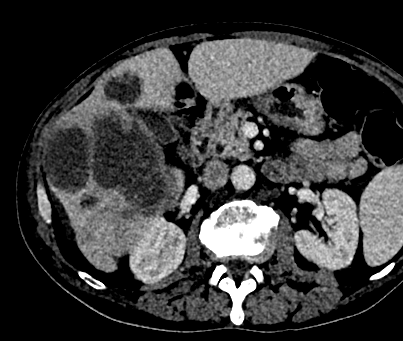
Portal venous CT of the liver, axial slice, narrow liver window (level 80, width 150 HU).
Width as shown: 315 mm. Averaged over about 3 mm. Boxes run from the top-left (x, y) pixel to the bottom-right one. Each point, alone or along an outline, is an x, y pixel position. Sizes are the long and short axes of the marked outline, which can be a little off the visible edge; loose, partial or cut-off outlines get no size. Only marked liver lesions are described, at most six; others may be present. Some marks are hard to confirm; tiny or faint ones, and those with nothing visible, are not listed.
- Findings: This slice shows three marked areas, which belong to two liver lesions. (1a) Lobulated hypoattenuating, poorly enhancing part mainly in the right lobe, 11.4 x 7.0 cm overall, within (40, 112) to (177, 219). (2) Rounded hypoattenuating lesion, 3.0 x 2.6 cm, mainly in the right lobe, within (104, 72) to (141, 104). (1b) 1.4 x 1.1 cm hypoattenuating part in the right liver lobe, within (80, 195) to (97, 208).
- Appearance: Part 1a measures about 35 HU against about 80 HU in the liver around it. Its outline is notched, as when neighboring lesions touch.
- Impression: Multiple liver lesions in the right lobe, up to 11.4 cm here. All are hypoattenuating to the liver.